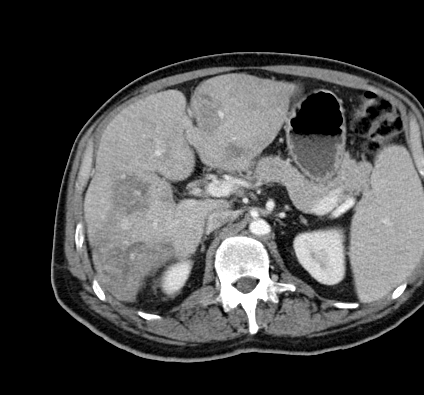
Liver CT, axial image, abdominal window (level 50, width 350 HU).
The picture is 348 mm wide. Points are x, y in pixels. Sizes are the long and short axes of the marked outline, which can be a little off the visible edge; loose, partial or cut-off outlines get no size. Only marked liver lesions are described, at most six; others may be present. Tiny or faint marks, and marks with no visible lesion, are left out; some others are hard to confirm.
FINDINGS: There are four marked areas on this slice; they are parts of three liver lesions. (1a) Large lobulated hypoattenuating part in the right hepatic lobe, at (122, 267). (1b) Hypoattenuating part, 37 x 35 mm, in the right liver lobe, at (130, 193). (2) Hypoattenuating lesion, 33 x 22 mm, mainly in the left lobe, at (205, 109). (3) Hypoattenuating focal lesion, 16 x 13 mm, in the left lobe, at (233, 151). Part 1a measures about 65 HU against about 100 HU in the liver around it. It may consist of adjoining lesions.
Conclusion: Multiple liver lesions in both lobes. All are hypoattenuating to the liver.